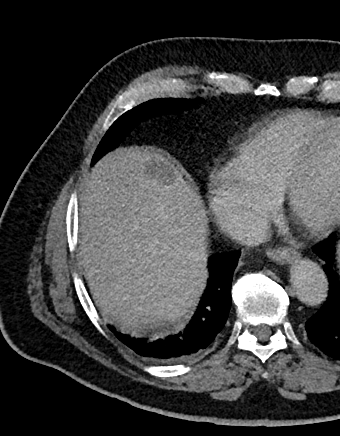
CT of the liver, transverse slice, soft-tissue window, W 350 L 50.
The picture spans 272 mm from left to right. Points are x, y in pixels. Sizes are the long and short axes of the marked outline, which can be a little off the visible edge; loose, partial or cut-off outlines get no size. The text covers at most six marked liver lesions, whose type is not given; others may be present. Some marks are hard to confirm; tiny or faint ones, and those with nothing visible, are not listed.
- Findings: An oval hypoattenuating lesion is seen mainly in the right lobe. It is larger on the slices below.
- Appearance: It measures about 30 HU against about 65 HU in the liver around it.
- Position: (163, 171).
- Impression: Oval hypoattenuating lesion mainly in the right lobe on this slice.